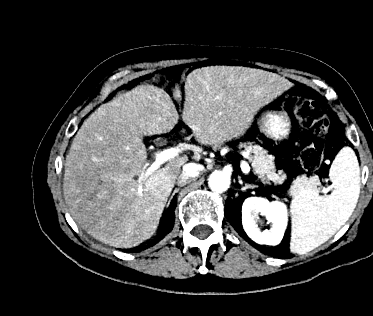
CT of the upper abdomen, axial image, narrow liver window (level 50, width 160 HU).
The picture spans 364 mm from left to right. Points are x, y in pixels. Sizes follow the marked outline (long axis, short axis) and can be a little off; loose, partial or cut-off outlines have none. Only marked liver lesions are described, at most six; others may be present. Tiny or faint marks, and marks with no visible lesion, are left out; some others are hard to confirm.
Findings: This slice shows a hypoattenuating lesion in the right hepatic lobe, about 3 mm. It is too small to characterize. Location on the image: (135, 177).
IMPRESSION: Hypoattenuating lesion in the right hepatic lobe, up to 3 mm here.